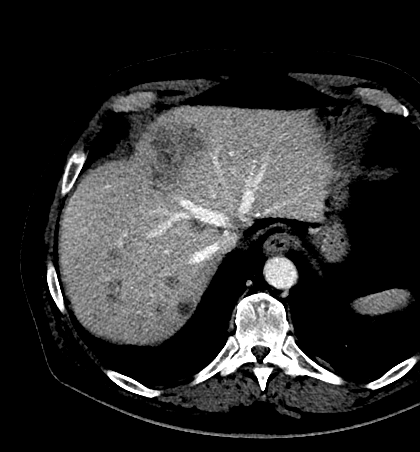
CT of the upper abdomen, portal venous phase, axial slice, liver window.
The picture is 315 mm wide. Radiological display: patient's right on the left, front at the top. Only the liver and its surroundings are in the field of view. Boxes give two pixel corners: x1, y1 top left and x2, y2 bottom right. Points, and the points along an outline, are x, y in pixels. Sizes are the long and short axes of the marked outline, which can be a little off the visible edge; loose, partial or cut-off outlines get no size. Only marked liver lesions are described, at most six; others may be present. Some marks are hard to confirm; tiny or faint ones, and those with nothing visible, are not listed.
FINDINGS: Six marked liver lesions are seen on this slice. (1) 5.4 x 4.2 cm hypoattenuating lesion in the liver, outline 164,121 182,122 194,127 202,135 205,141 205,147 176,181 161,187 155,187 148,178 146,172 147,148 144,140 144,135 145,131 148,128. (2) 1.7 x 0.8 cm hypoattenuating lesion in the right liver lobe, toward the back, outline 115,281 119,281 120,285 117,288 117,299 112,302 109,301 107,297 110,292 108,285 111,282. (3) Rounded hypoattenuating lesion, 1.2 x 1.1 cm, in the right lobe, posteriorly, subcapsular, outline 180,302 188,302 191,304 192,308 188,314 181,315 177,311 177,305. (4) 1.2 x 0.8 cm ovoid hypoattenuating focal lesion in the liver, outline 193,219 200,221 204,225 204,228 200,231 195,230 191,225 191,220. (5) 1.0 x 0.8 cm hypoattenuating focal lesion in the right hepatic lobe, outline 168,277 175,278 177,280 177,284 173,287 168,286 166,284 166,279. (6) Hypoattenuating lesion in the right lobe, at (113, 254). This slice passes near its upper end. Lesion 1 measures about 80 HU against about 105 HU in the liver around it.
Conclusion: Six liver lesions, the largest 5.4 cm on this slice. All are hypoattenuating to the liver.